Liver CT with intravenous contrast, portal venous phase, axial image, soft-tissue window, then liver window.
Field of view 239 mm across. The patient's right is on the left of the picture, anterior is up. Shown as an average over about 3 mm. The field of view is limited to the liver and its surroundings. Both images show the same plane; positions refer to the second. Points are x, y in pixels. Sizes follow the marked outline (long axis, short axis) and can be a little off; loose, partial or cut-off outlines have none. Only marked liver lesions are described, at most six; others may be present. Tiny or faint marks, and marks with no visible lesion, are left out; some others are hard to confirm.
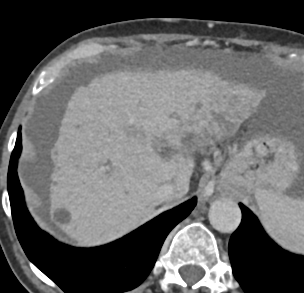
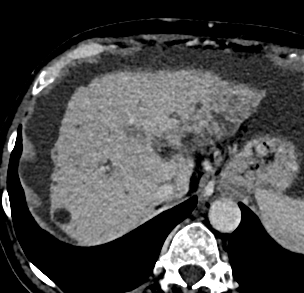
This slice shows three marked liver lesions. (1) Lobulated hypoattenuating mass lesion, mostly in the left hepatic lobe, at (188, 137). (2) 14 x 12 mm rounded hypoattenuating lesion in the right lobe, posteriorly, at (62, 216). (3) 6 mm hypoattenuating lesion in the left lobe, at (198, 106). Lesion 3 is too small to characterize. Lesion 1 is hypoattenuating to the liver parenchyma by about 35 HU (55 versus 90 HU). It enhances only in part, measuring from about 20 to 90 HU. Its outline is notched, as when neighboring lesions touch.